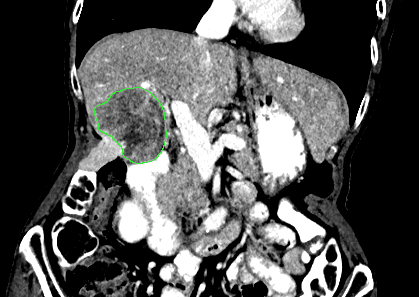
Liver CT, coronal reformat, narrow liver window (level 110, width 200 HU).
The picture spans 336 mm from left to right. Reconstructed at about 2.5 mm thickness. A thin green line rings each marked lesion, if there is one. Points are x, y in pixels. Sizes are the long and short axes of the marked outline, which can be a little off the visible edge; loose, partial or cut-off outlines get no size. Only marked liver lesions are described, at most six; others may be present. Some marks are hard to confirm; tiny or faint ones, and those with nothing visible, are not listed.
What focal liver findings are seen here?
A hypoattenuating lesion is seen mostly in the right hepatic lobe; it measures about 63 by 50 mm on this plane.
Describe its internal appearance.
Its attenuation is about 90 HU; the adjacent liver is about 130 HU. Its attenuation is heterogeneous, from about 50 to 120 HU.